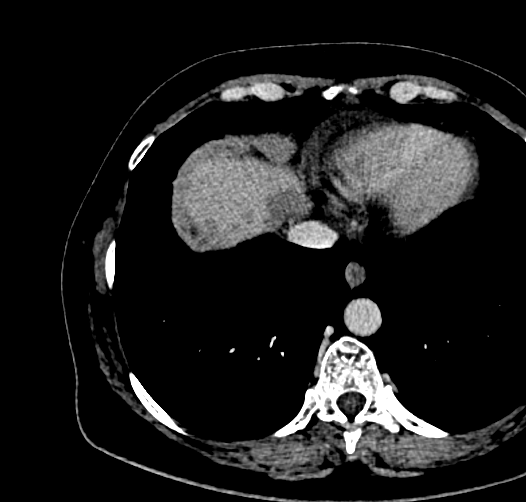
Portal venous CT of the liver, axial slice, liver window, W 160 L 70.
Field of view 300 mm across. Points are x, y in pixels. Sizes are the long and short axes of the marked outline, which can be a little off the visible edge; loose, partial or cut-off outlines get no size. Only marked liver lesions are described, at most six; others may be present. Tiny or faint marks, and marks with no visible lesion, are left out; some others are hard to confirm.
Findings: This slice shows a hypoattenuating lesion in the liver. This slice passes near its upper end. It is hypoattenuating to the liver parenchyma by about 25 HU (55 versus 80 HU). Position: (284, 207).
Conclusion: Hypoattenuating lesion in the liver.